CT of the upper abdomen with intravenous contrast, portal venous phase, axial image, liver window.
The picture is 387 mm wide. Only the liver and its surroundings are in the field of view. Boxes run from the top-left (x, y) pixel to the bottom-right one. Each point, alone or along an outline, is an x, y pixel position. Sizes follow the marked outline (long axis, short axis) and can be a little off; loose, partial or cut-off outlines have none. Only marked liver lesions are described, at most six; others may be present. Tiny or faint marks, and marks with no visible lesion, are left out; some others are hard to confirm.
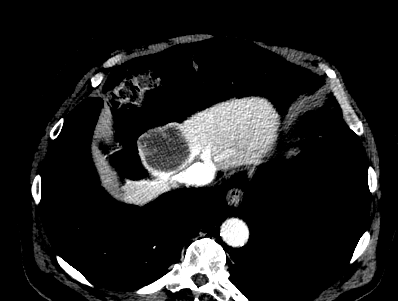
Rounded poorly enhancing, hypoattenuating mass lesion in the liver, subcapsular, about 5.2 x 4.6 cm. It is hypoattenuating to the liver parenchyma by about 80 HU (45 versus 125 HU). Its edge follows 169,126 174,126 180,131 188,144 188,147 190,151 189,156 182,168 178,170 161,171 153,169 145,162 139,149 138,141 140,137 145,133 154,130 161,130.